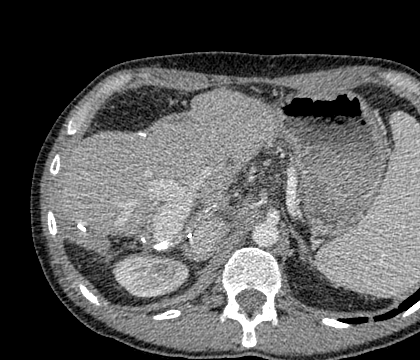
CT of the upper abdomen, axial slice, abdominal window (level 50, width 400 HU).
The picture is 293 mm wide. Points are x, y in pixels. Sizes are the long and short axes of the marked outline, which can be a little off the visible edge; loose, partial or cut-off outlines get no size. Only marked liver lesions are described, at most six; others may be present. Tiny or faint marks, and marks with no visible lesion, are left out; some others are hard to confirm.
Findings: There is a hypoattenuating focal lesion in the liver. Location on the image: (230, 161).
Conclusion: Hypoattenuating focal lesion in the liver on this slice.